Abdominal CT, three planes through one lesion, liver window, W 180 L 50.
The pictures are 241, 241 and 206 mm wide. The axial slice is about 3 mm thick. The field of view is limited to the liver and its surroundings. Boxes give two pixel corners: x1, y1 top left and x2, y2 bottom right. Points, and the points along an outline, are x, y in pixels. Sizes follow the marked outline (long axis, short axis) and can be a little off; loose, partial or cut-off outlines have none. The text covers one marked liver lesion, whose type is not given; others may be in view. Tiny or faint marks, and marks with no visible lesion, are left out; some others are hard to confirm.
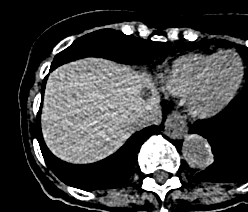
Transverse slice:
Rounded hypoattenuating lesion in the liver, about 12 x 12 mm. Its attenuation is about 20 HU; the adjacent liver is about 70 HU. Its outline runs through 145,87 150,89 151,91 151,95 147,99 142,98 140,95 141,90.
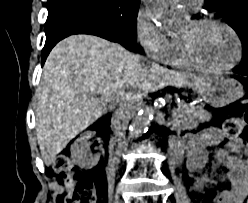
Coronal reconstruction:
13 x 11 mm. Its outline runs through 143,58 147,58 150,60 151,66 149,68 144,68 141,66 139,62.
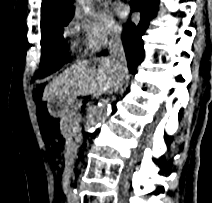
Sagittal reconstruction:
13 x 11 mm. Its edge follows 91,58 93,58 99,62 99,65 97,68 90,68 87,66 88,61.
Conclusion: The lesion is 1.3 x 1.3 x 1.1 cm in extent (transverse x anteroposterior x craniocaudal), about 0.86 mL.